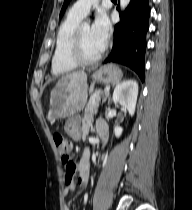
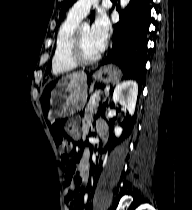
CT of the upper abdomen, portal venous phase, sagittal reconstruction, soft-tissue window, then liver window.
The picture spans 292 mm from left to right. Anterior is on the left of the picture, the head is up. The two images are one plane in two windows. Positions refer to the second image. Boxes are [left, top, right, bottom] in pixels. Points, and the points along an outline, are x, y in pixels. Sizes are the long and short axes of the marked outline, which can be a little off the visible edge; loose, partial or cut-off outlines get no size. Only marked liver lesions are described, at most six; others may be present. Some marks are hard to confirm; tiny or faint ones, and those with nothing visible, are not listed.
Description: Hypoattenuating lesion in the left liver lobe. It measures about 65 HU against about 95 HU in the liver around it. Its outline is notched, as when neighboring lesions touch. Position: (61, 92).
IMPRESSION: Hypoattenuating lesion in the left liver lobe.